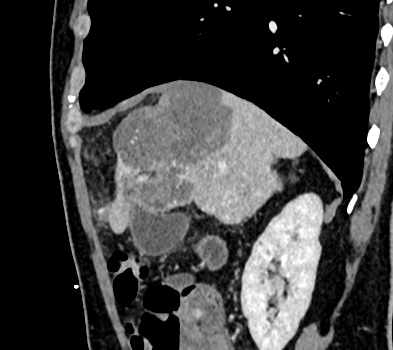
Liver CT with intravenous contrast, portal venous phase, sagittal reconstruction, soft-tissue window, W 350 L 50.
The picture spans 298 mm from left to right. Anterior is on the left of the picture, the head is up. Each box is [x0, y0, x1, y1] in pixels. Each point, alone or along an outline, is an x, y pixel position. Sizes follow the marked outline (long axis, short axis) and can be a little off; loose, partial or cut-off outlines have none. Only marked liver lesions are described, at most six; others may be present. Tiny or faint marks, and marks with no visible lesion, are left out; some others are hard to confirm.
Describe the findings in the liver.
Lobulated poorly enhancing, hypoattenuating lesion mainly in the right lobe, abutting the liver capsule, about 105 x 68 mm overall.
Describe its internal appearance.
It is hypoattenuating to the liver parenchyma by about 60 HU (45 versus 105 HU). It may consist of adjoining lesions.
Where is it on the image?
Its edge follows 180,82 216,88 221,101 231,110 230,126 227,139 220,148 197,163 183,166 182,176 191,185 187,200 153,209 136,198 139,183 153,173 125,163 117,147 116,135 121,125 134,113 156,110 162,106 167,88.